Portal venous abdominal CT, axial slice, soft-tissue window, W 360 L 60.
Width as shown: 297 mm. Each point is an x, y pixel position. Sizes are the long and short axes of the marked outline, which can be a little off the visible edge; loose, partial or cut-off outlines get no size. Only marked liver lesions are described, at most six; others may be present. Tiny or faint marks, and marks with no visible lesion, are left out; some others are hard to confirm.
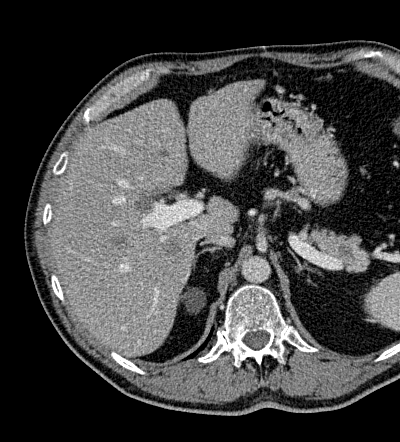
This slice shows four marked areas, which belong to three liver lesions. (1) Round poorly enhancing, hypoattenuating lesion in the right hepatic lobe, at (144, 205). It is larger on the slices above. (2a) Rounded hypoattenuating, poorly enhancing part in the right liver lobe, at (171, 247). It is larger on the slices below. (2b) Hypoattenuating part, in the right liver lobe, at (119, 240). This slice passes near its upper end. (3) Hypoattenuating lesion, in the liver, at (164, 153). Lesion 1 measures about 45 HU against about 85 HU in the liver around it.